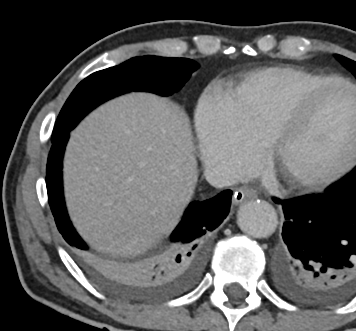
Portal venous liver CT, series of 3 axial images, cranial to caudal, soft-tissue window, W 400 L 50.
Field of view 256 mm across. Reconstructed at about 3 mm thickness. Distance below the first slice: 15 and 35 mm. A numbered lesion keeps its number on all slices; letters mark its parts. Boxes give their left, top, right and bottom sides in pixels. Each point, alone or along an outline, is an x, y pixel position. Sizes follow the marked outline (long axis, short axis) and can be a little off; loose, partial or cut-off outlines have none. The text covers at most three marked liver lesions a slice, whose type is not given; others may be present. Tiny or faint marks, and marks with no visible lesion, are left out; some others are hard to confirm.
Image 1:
No liver lesion is outlined on this slice. Liver attenuation is about 80 HU.
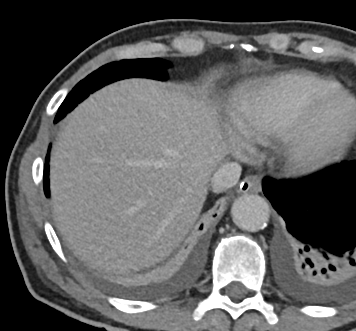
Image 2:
No focal liver lesion is marked on this slice. The liver measures about 75 HU.
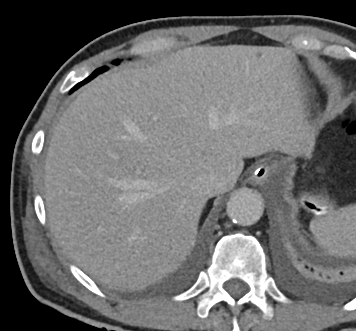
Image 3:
(1) This slice shows a hypoattenuating lesion in the left lobe, about 0.4 cm. At this size it is too small to characterize. Location on the image: left=256, top=52, right=261, bottom=57.
Conclusion: The scan holds one marked liver lesion in the left lobe.